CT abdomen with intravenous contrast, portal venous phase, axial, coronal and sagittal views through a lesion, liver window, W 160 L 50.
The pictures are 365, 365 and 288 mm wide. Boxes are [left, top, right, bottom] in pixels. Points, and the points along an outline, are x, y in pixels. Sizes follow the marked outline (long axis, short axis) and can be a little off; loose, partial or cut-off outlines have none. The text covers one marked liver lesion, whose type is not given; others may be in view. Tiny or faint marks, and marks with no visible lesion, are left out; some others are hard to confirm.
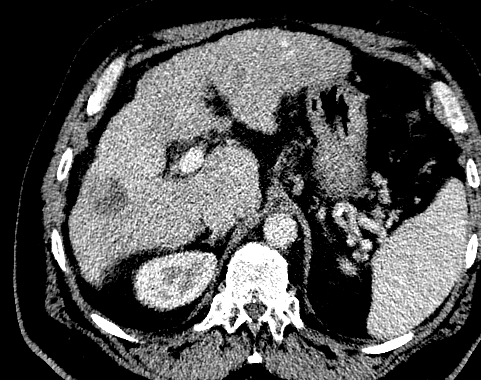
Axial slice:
This slice shows a hypoattenuating lesion in the right hepatic lobe. It is hypoattenuating to the liver parenchyma by about 25 HU (50 versus 75 HU). Position: (107, 197).
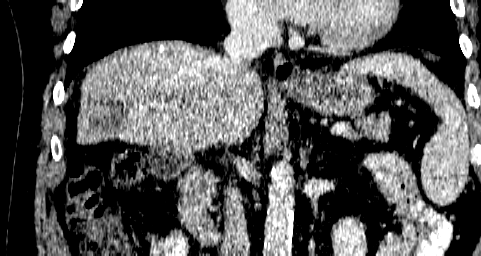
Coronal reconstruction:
3.3 x 3.1 cm. It lies within [87, 98, 127, 134].
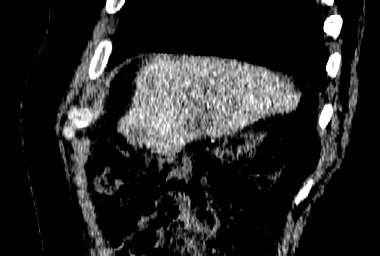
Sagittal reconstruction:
3.0 x 2.6 cm. Location on the image: [179, 98, 214, 134].
Conclusion: Hypoattenuating lesion in the right hepatic lobe.